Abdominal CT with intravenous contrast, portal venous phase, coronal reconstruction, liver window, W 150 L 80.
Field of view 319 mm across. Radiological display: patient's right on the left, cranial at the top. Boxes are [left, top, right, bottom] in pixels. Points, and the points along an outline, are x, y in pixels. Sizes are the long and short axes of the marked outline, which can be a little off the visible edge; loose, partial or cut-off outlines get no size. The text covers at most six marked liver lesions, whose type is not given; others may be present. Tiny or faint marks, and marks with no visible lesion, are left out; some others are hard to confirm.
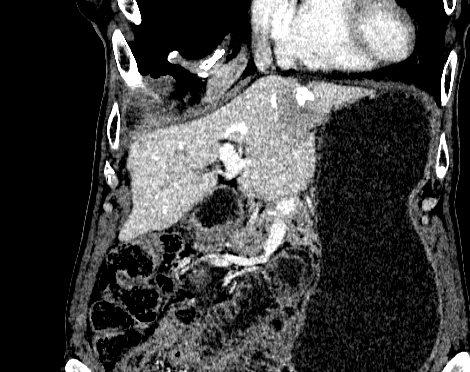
{"findings": "A heterogeneous lesion is seen in the left liver lobe.", "position": "It lies at (294, 111).", "impression": "Heterogeneous lesion in the left liver lobe."}